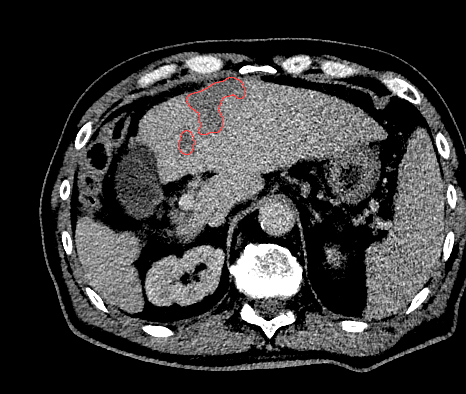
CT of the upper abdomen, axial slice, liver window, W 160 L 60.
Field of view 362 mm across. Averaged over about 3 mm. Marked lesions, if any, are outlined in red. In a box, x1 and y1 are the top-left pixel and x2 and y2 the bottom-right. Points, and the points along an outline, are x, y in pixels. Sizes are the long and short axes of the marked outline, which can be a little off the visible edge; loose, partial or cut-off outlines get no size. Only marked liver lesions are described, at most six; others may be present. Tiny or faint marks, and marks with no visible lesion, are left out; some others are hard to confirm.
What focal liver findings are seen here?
This slice shows two marked areas that join into one lesion outside it. (1a) Hypoattenuating part, 5.1 x 3.3 cm overall, in the liver, at (207, 102). (1b) Hypoattenuating part, 1.8 x 1.1 cm, in the liver, at (186, 144).
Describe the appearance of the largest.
Part 1a is hypoattenuating to the liver parenchyma by about 20 HU (50 versus 70 HU). It could be a cluster of lesions or two adjacent lesions that have merged.